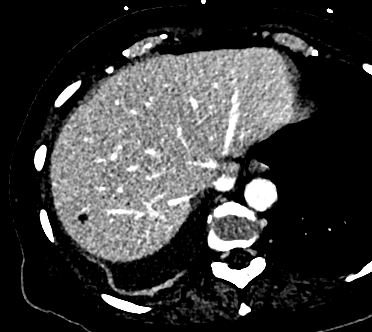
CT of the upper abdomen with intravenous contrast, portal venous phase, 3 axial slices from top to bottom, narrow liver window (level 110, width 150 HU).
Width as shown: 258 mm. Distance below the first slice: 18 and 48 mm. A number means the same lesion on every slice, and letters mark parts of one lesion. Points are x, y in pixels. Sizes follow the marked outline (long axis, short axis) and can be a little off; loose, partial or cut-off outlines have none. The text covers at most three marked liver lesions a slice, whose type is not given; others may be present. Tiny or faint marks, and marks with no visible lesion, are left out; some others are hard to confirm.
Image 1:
(1) A hypoattenuating lesion is seen in the right liver lobe; it measures about 0.6 cm on this slice. At this size it is too small to characterize. It lies at (83, 217).
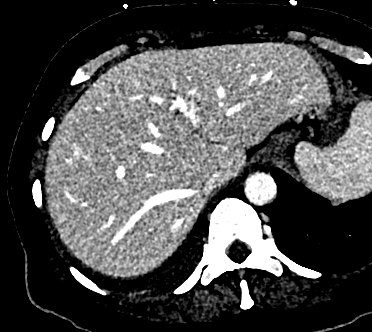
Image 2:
No focal liver lesion is marked on this slice. Liver attenuation is about 120 HU.
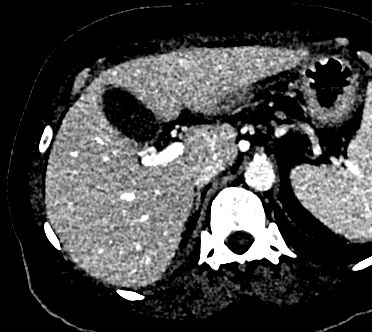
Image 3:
No liver lesion is outlined on this slice. Liver attenuation is about 125 HU.
Conclusion: The scan holds one marked liver lesion in the right lobe.